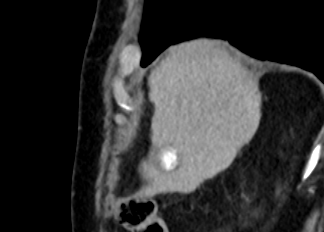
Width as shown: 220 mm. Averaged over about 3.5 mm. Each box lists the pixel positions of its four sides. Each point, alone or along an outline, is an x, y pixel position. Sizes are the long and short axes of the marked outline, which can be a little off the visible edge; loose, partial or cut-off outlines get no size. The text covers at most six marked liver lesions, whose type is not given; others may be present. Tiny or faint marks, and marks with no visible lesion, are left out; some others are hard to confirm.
CT abdomen, sagittal reformatted image, soft-tissue window.
There is a heterogeneous lesion in the right hepatic lobe. Its attenuation is heterogeneous, from about 65 to 240 HU. Location on the image: (168, 158).